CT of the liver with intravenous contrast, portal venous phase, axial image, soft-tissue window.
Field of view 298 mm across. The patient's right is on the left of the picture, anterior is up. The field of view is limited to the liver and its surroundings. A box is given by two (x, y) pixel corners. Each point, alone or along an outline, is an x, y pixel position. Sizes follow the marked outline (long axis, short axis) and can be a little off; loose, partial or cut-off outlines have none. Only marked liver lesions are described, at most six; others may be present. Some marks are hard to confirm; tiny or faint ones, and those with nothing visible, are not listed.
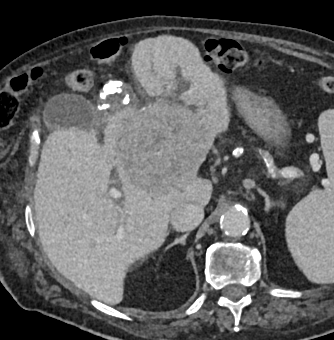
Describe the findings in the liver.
This slice shows a large lobulated hypoattenuating mass lesion in the liver, subcapsular.
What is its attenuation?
It is hypoattenuating to the liver parenchyma by about 25 HU (75 versus 100 HU). Its outline is notched, as when neighboring lesions touch. It contains markedly hyperattenuating material (over 1000 HU) at (109, 88).
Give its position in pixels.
Location on the image: (160, 147).